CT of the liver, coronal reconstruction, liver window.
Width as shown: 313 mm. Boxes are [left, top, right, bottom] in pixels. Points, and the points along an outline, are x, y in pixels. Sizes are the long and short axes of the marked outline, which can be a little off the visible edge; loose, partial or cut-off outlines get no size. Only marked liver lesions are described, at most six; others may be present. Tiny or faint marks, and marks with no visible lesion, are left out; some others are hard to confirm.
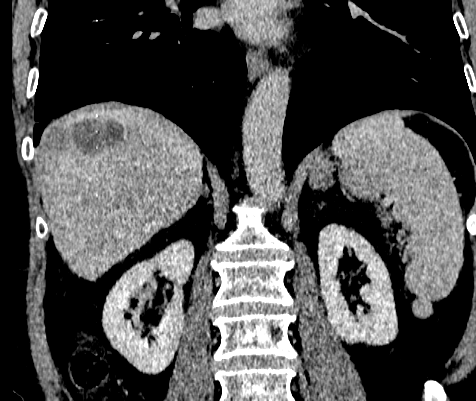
Findings: This plane shows a hypoattenuating lesion in the right liver lobe, about 53 by 25 mm. Its attenuation is about 50 HU; the adjacent liver is about 80 HU. Its edge follows 85,119 96,119 101,120 102,122 105,120 114,120 119,123 123,129 121,142 118,145 103,149 93,155 83,154 72,145 60,152 53,152 46,148 44,145 45,135 52,126 71,128 75,123.
Summary: Hypoattenuating lesion in the right liver lobe, up to 5.3 cm here.